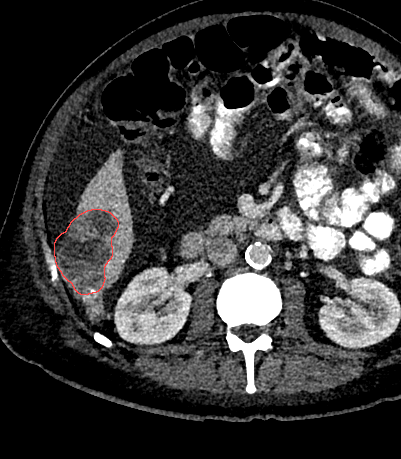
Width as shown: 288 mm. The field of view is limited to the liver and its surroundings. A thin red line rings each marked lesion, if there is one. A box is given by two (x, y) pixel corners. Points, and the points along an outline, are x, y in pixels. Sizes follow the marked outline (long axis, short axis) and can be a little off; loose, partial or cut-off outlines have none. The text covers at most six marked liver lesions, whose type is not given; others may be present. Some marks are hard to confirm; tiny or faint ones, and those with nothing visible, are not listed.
Portal venous abdominal CT, transverse slice, liver window, W 200 L 90.
- Findings: There is a hypoattenuating mass lesion in the right lobe, measuring about 62 by 41 mm.
- Appearance: It measures about 55 HU against about 105 HU in the liver around it. It is partially enhancing, ranging from about 25 to 85 HU.
- Impression: Hypoattenuating mass lesion in the right lobe, 6.2 cm on this slice.